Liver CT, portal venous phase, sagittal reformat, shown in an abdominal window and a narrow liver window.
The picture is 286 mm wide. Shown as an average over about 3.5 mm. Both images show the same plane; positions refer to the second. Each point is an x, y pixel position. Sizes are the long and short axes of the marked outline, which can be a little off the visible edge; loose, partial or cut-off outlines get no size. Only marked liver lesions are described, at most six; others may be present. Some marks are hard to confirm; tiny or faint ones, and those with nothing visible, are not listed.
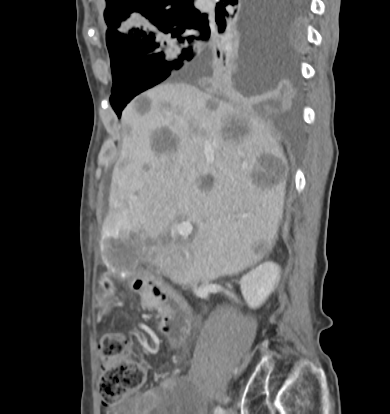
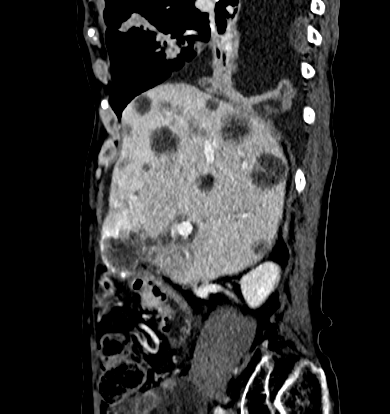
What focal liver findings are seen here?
This plane shows at least 12 marked areas, which belong to at least nine liver lesions. (1) Rounded poorly enhancing, hypoattenuating mass, 3.1 x 2.9 cm, in the liver, at (123, 255). (2a) Rounded hypoattenuating part in the right lobe, posteriorly, at (269, 171). This plane passes near its edge. (3a) Hypoattenuating part in the liver, at (164, 142). Only its margin lies in this plane. (2b) Rounded poorly enhancing, hypoattenuating part in the right lobe, at (235, 128). Only its margin lies in this plane. (4) Hypoattenuating lesion, 1.4 x 1.3 cm, in the liver, abutting the liver capsule, at (142, 105). (5) 1.5 x 1.2 cm rounded hypoattenuating lesion in the right liver lobe, at (205, 182).
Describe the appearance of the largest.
Lesion 1 is hypoattenuating to the liver parenchyma by about 40 HU (45 versus 85 HU).